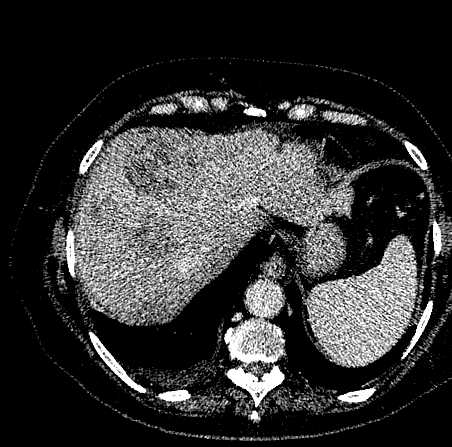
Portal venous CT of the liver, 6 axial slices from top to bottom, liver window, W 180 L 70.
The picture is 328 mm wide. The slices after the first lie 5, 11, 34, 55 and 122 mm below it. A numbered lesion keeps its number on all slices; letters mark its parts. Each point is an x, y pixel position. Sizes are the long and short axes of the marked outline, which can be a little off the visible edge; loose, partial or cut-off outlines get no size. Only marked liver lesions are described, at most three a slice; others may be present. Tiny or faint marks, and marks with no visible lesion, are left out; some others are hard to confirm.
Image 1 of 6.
This slice shows five marked liver lesions. (1) 58 by 49 mm hypoattenuating mass lesion in the liver, at (157, 161). (2) Hypoattenuating lesion, 38 by 32 mm, mostly in the right hepatic lobe, at (153, 238). (3) Mildly hypoattenuating focal lesion, in the right liver lobe, at (104, 213). Lesion 1 is hypoattenuating to the liver parenchyma by about 20 HU (65 versus 85 HU).
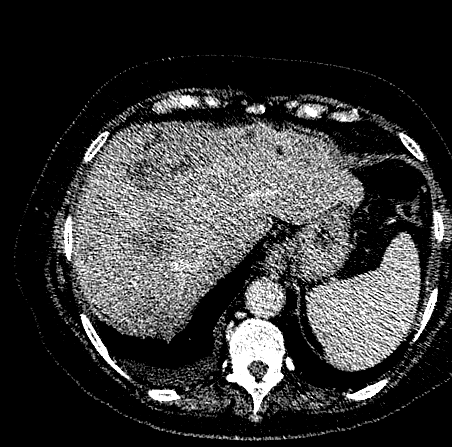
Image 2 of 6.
There are at least five marked areas on this slice; they are parts of at least four liver lesions. (1a) Large hypoattenuating part in the liver, at (161, 157). (2) Hypoattenuating lesion, mainly in the right lobe, at (153, 238). (4) Faintly hypoattenuating lesion, in the right lobe, posteriorly, at (149, 314). Part 1a's attenuation is about 65 HU; the adjacent liver is about 85 HU.
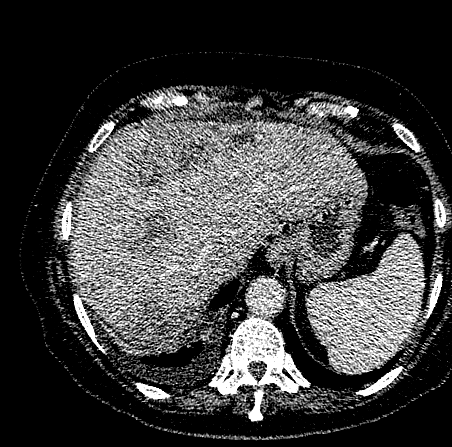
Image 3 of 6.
There are four marked areas on this slice; they are parts of three liver lesions. (1a) Large faintly hypoattenuating part, in the liver, at (165, 157). (2) Hypoattenuating lesion, mostly in the right hepatic lobe, at (151, 234). (4) Slightly hypoattenuating lesion, in the right lobe, toward the back, at (148, 314). Part 1a's attenuation is about 70 HU; the adjacent liver is about 85 HU.
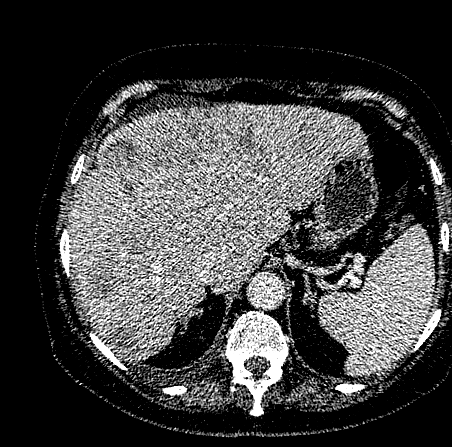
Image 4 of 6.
At least three marked liver lesions are seen on this slice. (5) Hypoattenuating lesion mostly in the right hepatic lobe, at (122, 155). It is larger on the slices below. (6) Hypoattenuating focal lesion in the right lobe, at (103, 280). (7) Hypoattenuating lesion, in the right lobe, posteriorly, at (118, 328). Lesion 5's attenuation is about 70 HU; the adjacent liver is about 90 HU. Its outline is notched, as when neighboring lesions touch.
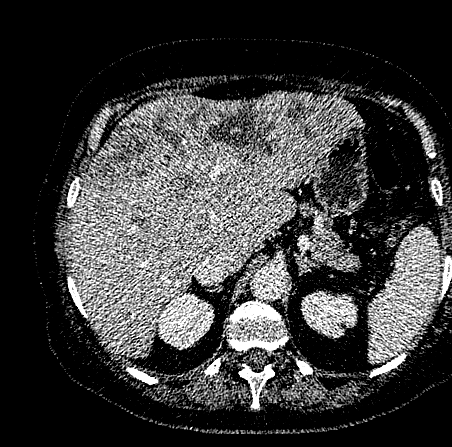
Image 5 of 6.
This slice shows four marked areas, which belong to three liver lesions. (5) Large hypoattenuating mass, in the liver, abutting the liver capsule, at (246, 127). (8) Hypoattenuating lesion, in the liver, at (183, 183). (9a) Poorly enhancing, hypoattenuating part, 17 by 14 mm, in the left lobe, at (296, 112). Lesion 5 measures about 60 HU against about 85 HU in the liver around it. It may consist of adjoining lesions.
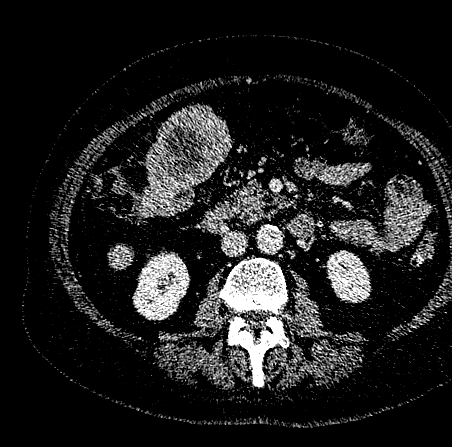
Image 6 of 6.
(10) There is a hypoattenuating, poorly enhancing lesion in the liver. Its attenuation is about 40 HU; the adjacent liver is about 80 HU. It lies at (195, 156).
Summary: The scan holds more than 15 marked liver lesions in both lobes.